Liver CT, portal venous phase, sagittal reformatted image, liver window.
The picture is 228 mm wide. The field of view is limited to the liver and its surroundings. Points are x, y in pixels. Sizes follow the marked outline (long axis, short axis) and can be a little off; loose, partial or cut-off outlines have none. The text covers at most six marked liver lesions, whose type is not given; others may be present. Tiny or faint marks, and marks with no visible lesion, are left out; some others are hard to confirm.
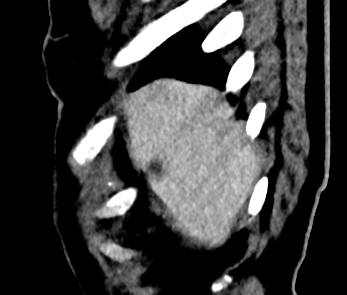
- Findings: There is an ovoid hypoattenuating lesion in the right lobe, measuring about 13 x 9 mm.
- Appearance: It measures about 20 HU against about 100 HU in the liver around it.
- Position: (156, 169).
- Impression: Ovoid hypoattenuating lesion in the right lobe, up to 1.3 cm here.